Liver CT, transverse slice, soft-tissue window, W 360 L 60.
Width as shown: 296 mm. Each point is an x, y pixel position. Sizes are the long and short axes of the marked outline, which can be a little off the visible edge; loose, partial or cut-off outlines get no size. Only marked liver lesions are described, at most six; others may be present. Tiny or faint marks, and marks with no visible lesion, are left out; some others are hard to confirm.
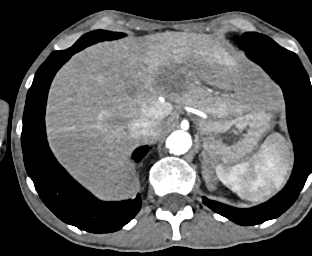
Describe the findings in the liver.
There is a large hypoattenuating mass lesion in the left hepatic lobe, subcapsular.
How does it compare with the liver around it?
It is hypoattenuating to the liver parenchyma by about 30 HU (65 versus 95 HU). It may consist of adjoining lesions.
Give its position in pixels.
Location on the image: (174, 79).